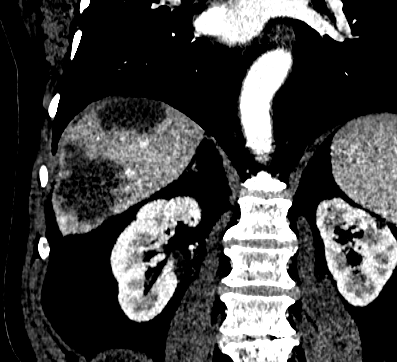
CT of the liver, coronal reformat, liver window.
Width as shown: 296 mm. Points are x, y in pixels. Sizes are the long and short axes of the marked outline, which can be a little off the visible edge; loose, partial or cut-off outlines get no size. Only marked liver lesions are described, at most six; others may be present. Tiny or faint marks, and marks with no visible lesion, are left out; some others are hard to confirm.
FINDINGS: Two marked liver lesions are seen on this plane. (1) 65 by 54 mm hypoattenuating mass lesion in the right lobe, at (88, 189). (2) Ovoid hypoattenuating lesion, 52 by 28 mm, in the right lobe, at (141, 115). Lesion 1's attenuation is about 35 HU; the adjacent liver is about 95 HU. It is heterogeneous, ranging from about 10 to 75 HU.
Impression: Multiple liver lesions in the right lobe, up to 6.5 cm here.